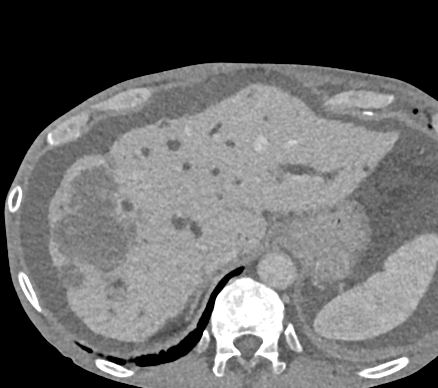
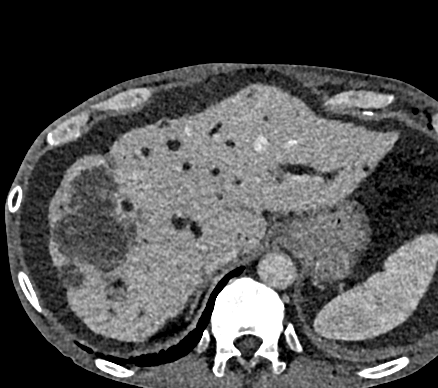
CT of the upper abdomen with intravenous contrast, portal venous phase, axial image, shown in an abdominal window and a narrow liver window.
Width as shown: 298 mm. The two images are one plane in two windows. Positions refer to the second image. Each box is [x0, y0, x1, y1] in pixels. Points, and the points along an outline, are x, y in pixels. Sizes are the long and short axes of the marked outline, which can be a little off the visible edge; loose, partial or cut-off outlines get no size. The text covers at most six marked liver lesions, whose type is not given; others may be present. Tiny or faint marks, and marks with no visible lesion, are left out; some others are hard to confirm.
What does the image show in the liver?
This slice shows a lobulated poorly enhancing, hypoattenuating lesion in the right liver lobe, about 92 x 58 mm overall.
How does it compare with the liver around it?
It measures about 45 HU against about 95 HU in the liver around it. It may consist of adjoining lesions.
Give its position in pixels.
Outline: 108,159 114,162 112,175 120,208 125,213 141,213 137,240 125,260 107,275 79,263 83,283 78,288 68,287 59,270 71,260 54,247 51,226 71,181 83,170 104,166.